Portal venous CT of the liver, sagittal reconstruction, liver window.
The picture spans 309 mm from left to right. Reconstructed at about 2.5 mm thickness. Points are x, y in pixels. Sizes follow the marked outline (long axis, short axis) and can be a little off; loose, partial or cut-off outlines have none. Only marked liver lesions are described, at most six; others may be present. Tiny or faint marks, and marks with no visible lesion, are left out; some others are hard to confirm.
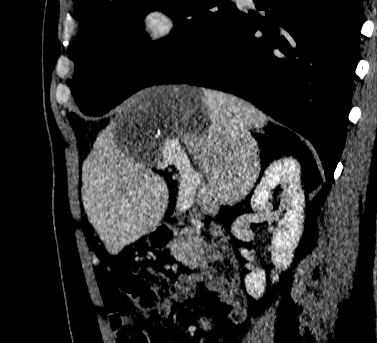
On this image: This plane shows a hypoattenuating, poorly enhancing mass lesion in the liver, subcapsular, about 84 x 53 mm. It measures about 50 HU against about 100 HU in the liver around it.
Summary: Hypoattenuating, poorly enhancing mass lesion in the liver, 8.4 cm on this plane.